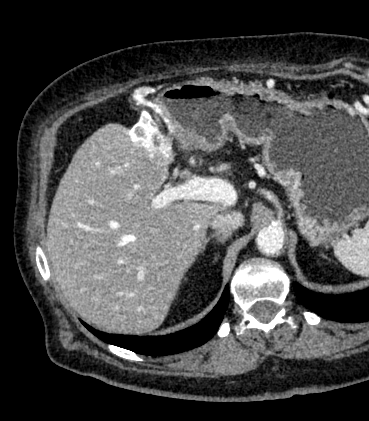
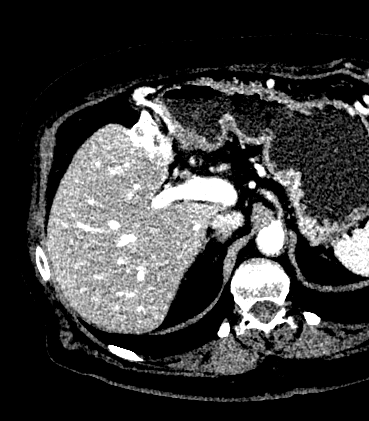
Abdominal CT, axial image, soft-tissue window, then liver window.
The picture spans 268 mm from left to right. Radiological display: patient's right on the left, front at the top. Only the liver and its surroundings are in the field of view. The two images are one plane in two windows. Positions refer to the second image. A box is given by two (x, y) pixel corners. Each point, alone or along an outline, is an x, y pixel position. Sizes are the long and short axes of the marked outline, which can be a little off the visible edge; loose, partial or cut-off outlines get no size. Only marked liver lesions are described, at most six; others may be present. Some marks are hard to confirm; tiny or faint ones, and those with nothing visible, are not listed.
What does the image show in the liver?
A hyperattenuating lesion is seen in the liver.
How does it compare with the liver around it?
It is hyperattenuating to the liver parenchyma by about 80 HU (175 versus 95 HU). It is heterogeneous. A markedly hyperattenuating focus of over 500 HU lies within it at (149, 129).
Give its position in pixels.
Position: (143, 132).